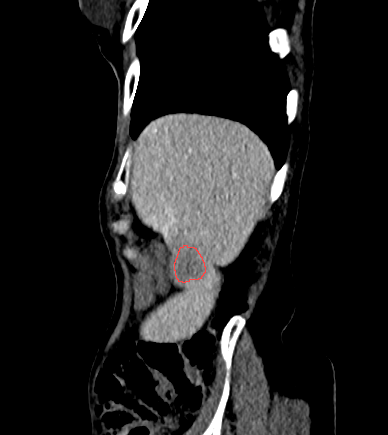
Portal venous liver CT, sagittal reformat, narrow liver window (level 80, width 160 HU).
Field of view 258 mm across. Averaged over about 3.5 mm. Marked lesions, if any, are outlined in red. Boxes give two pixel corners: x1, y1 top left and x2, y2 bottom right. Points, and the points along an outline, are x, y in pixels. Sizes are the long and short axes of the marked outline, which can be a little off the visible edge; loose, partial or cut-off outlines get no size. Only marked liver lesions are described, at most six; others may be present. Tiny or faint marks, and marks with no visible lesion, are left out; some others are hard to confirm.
- Findings: A round hypoattenuating lesion is seen in the right liver lobe; it measures about 24 by 20 mm on this plane.
- Appearance: It measures about 70 HU against about 90 HU in the liver around it.
- Impression: Round hypoattenuating lesion in the right liver lobe, 2.4 cm on this plane.